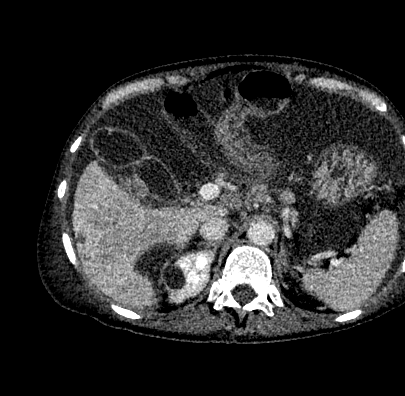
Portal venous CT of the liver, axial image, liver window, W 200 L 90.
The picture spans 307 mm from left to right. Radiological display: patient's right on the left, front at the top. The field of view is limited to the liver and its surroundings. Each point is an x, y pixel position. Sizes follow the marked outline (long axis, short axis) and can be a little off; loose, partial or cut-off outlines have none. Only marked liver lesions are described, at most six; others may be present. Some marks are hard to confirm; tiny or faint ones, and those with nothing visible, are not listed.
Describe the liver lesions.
This slice shows a hypoattenuating lesion in the right lobe.
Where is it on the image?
It lies at (81, 239).